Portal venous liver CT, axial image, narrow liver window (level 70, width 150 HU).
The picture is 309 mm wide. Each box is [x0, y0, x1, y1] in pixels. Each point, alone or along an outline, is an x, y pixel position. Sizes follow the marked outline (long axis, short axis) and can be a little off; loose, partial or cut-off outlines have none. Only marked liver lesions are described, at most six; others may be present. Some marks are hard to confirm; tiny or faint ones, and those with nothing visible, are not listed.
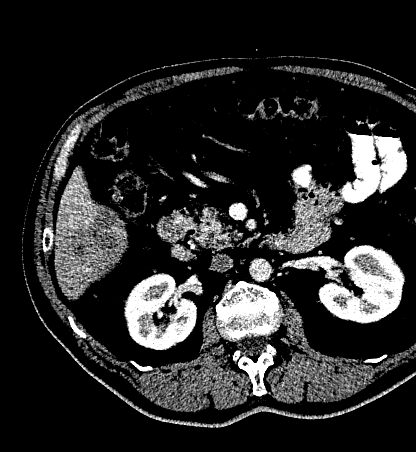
{"findings": "A hypoattenuating lesion is seen in the right liver lobe. This slice passes near its lower end.", "appearance": "It measures about 55 HU against about 75 HU in the liver around it.", "position": "It lies at (102, 236).", "impression": "Hypoattenuating lesion in the right liver lobe."}